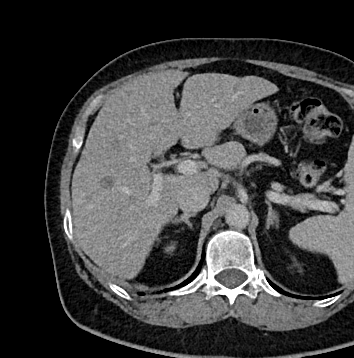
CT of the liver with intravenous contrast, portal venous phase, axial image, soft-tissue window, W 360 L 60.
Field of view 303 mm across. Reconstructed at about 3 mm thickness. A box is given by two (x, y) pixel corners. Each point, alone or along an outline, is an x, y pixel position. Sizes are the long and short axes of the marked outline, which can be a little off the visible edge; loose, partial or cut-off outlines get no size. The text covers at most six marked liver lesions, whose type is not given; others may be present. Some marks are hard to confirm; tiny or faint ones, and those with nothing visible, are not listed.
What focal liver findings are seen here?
This slice shows a hypoattenuating focal lesion in the right lobe, about 13 by 11 mm.
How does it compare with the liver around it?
Its attenuation is about 40 HU; the adjacent liver is about 80 HU.
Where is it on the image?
It lies within (100, 176)-(114, 188).